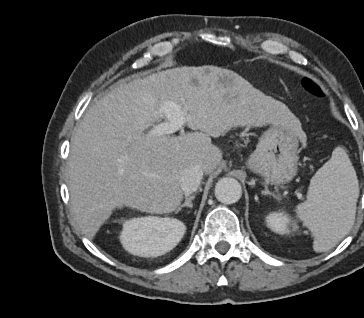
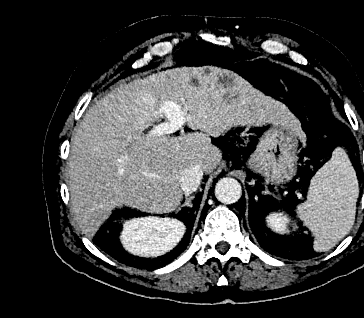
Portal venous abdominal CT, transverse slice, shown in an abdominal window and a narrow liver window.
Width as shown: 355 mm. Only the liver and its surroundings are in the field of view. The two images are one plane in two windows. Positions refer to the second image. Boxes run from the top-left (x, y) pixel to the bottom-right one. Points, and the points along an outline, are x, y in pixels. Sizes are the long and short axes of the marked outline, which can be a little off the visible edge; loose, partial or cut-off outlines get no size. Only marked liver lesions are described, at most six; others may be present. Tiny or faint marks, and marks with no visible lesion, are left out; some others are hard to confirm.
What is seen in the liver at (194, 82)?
Hypoattenuating lesion in the left lobe, about 10 by 8 mm. It is hypoattenuating to the liver parenchyma by about 50 HU (35 versus 85 HU).
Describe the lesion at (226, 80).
Lobulated hypoattenuating lesion in the left liver lobe, about 30 by 16 mm overall. Its attenuation is about 55 HU; the adjacent liver is about 85 HU. It could be a cluster of lesions or two adjacent lesions that have merged.
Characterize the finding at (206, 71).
Hypoattenuating lesion in the left liver lobe, about 6 mm. At this size it is too small to characterize.